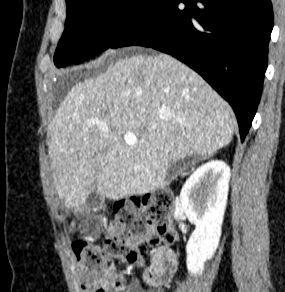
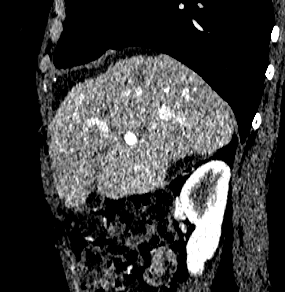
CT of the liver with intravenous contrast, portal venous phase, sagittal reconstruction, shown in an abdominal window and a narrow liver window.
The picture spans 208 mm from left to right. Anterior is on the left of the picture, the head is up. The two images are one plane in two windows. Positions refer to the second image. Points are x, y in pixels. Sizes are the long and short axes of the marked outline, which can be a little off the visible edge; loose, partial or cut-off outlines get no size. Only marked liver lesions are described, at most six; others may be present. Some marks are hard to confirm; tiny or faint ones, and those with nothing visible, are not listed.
FINDINGS: Hypoattenuating lesion in the right hepatic lobe. Location on the image: (137, 76).
Impression: Hypoattenuating lesion in the right hepatic lobe.